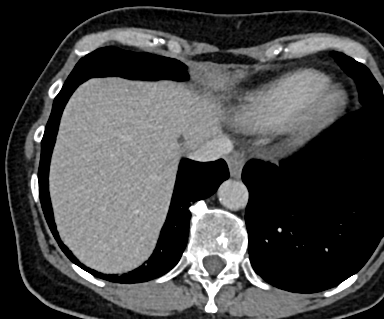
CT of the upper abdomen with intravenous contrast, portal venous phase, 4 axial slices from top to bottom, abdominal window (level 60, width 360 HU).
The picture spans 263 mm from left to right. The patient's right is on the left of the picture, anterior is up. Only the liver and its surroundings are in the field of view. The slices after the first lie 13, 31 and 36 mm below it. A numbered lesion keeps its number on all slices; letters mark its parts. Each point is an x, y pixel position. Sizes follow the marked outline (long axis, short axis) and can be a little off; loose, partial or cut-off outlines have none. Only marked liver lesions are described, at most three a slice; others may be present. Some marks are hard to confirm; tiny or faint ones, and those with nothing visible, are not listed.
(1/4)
(1) This slice shows a hypoattenuating focal lesion in the liver, about 0.6 cm. At this size it is too small to characterize. Location on the image: (180, 139).
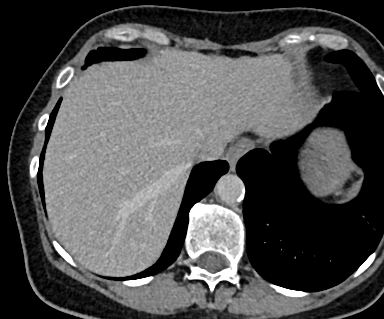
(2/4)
No liver lesion is outlined on this slice.
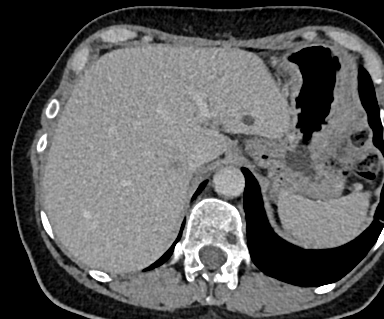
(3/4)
This slice shows two marked liver lesions. (2) Hypoattenuating focal lesion, 0.9 x 0.7 cm, in the left lobe, at (248, 120). (3) Hypoattenuating lesion in the liver, at (176, 165). This slice passes near its upper end. At this size, lesion 2 is too small to characterize.
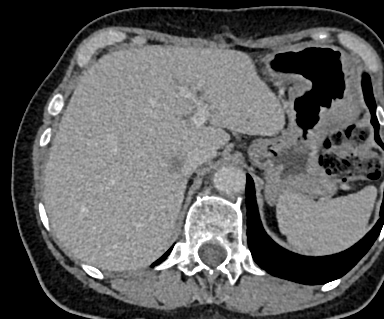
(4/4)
(3) Rounded hypoattenuating, poorly enhancing lesion in the liver, about 1.3 x 1.2 cm. It measures about 50 HU against about 90 HU in the liver around it. Position: (175, 165).
Impression: The scan holds three marked liver lesions. The largest is 1.2 x 1.2 x 1.1 cm in extent (transverse x anteroposterior x craniocaudal), about 0.78 mL.